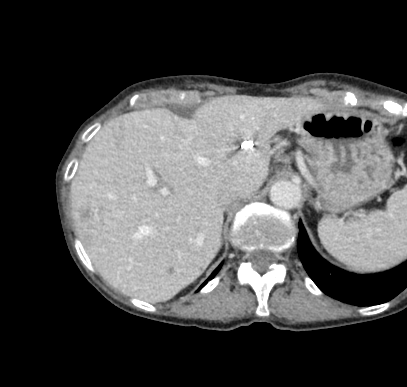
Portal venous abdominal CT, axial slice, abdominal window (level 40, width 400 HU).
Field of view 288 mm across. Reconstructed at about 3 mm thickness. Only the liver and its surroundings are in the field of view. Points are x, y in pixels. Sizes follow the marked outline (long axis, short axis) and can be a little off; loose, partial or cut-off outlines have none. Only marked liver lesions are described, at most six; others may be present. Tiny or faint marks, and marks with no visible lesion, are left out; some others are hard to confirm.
Two focal liver lesions are marked on this slice. (1) 5 mm hypoattenuating focal lesion in the right lobe, posteriorly, at (170, 270). (2) Hypoattenuating lesion in the right liver lobe, at (86, 214). This slice passes near its upper end. At this size, lesion 1 is too small to characterize.